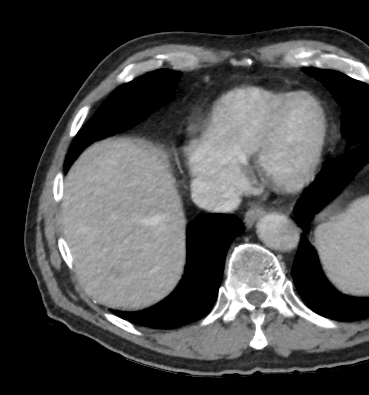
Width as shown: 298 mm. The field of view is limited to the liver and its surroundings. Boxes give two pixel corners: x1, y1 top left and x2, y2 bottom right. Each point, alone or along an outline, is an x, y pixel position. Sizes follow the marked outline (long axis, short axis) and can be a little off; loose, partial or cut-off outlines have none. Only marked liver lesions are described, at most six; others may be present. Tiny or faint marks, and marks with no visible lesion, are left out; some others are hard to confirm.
CT of the upper abdomen with intravenous contrast, portal venous phase, transverse slice, soft-tissue window.
Description: Hypoattenuating lesion in the right hepatic lobe, toward the back, about 7 x 5 mm. At this size it is too small to characterize. Its bounding box is x1=113 y1=269 x2=120 y2=275.
Conclusion: Hypoattenuating lesion, 7 mm, in the right hepatic lobe.